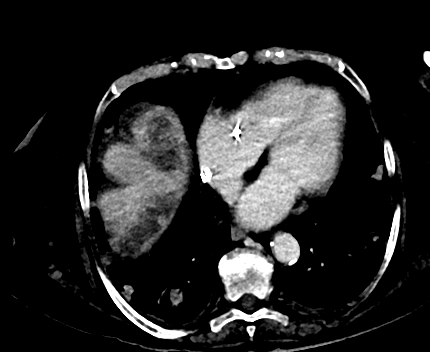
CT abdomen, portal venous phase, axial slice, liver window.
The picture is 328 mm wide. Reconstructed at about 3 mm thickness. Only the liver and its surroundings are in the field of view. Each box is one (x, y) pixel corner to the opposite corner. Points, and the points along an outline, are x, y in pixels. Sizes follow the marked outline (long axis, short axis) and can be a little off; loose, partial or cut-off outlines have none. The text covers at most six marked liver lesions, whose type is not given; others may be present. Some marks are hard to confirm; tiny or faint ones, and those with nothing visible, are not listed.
This slice shows two marked areas that join into one lesion outside it. (1a) Hypoattenuating part in the liver, at (163, 151). This slice passes near its upper end. (1b) Large hypoattenuating part, in the right hepatic lobe, subcapsular, at (150, 224). This slice passes near its upper end. Part 1a's attenuation is about 60 HU; the adjacent liver is about 100 HU.